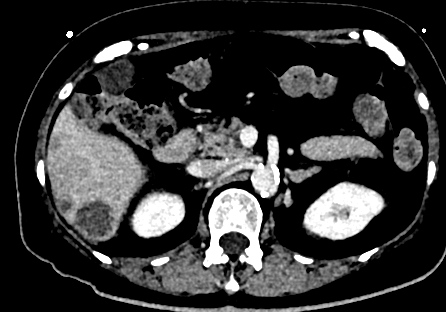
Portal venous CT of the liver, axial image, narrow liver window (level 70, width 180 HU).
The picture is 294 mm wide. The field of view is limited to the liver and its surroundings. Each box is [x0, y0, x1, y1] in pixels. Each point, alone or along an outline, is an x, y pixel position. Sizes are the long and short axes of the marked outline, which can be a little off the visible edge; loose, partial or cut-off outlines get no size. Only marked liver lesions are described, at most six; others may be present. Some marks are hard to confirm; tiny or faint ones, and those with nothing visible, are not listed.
{"findings": "This slice shows two marked liver lesions. (1) Lobulated poorly enhancing, hypoattenuating lesion, 42 by 25 mm overall, in the right lobe, toward the back, within [57, 194, 115, 237]. (2) Hypoattenuating lesion in the right lobe, at (54, 142). This slice passes near its lower end.", "appearance": "Lesion 1 is hypoattenuating to the liver parenchyma by about 55 HU (35 versus 90 HU). It may consist of adjoining lesions.", "impression": "Multiple liver lesions in the right lobe, up to 4.2 cm here."}